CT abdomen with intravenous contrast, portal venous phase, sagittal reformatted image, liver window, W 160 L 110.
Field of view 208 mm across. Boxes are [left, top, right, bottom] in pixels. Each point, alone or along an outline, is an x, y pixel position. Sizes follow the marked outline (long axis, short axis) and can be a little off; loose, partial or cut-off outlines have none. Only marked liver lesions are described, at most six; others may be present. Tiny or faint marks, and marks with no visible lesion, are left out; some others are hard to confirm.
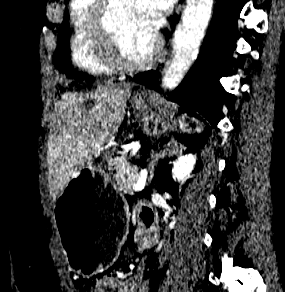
There is a hypoattenuating lesion in the left liver lobe, measuring about 9 by 7 mm. Its outline runs through 88,99 93,100 94,103 90,109 85,109 84,101.